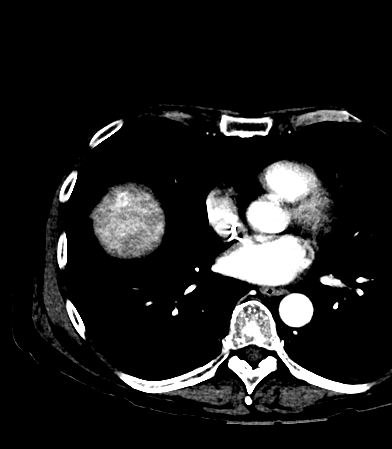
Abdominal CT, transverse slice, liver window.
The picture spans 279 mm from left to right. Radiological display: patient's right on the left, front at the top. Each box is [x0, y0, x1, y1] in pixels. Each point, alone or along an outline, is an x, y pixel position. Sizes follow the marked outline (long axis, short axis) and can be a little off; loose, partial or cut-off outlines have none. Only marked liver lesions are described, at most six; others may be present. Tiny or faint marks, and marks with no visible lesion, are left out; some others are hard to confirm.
{"findings": "A hyperattenuating lesion is seen in the right lobe.", "position": "It lies at (122, 200).", "impression": "Hyperattenuating lesion in the right lobe on this slice."}